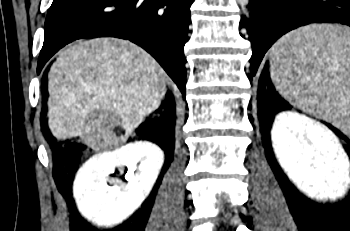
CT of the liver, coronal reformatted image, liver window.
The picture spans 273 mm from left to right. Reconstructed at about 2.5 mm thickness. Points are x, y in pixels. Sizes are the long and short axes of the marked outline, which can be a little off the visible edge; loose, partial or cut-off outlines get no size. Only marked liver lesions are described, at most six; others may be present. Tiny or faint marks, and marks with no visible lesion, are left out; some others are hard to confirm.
- Findings: There is a rounded hypoattenuating mass in the right hepatic lobe, measuring about 33 by 31 mm.
- Appearance: It measures about 95 HU against about 115 HU in the liver around it. Its attenuation is heterogeneous, from about 35 to 110 HU.
- Impression: Rounded hypoattenuating mass in the right hepatic lobe, up to 3.3 cm here.